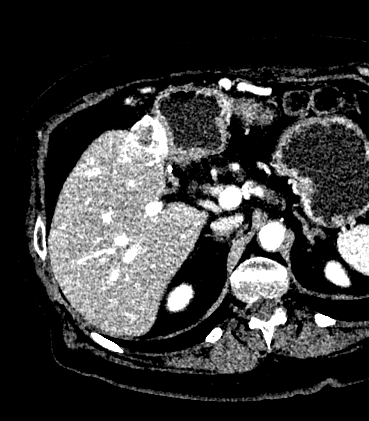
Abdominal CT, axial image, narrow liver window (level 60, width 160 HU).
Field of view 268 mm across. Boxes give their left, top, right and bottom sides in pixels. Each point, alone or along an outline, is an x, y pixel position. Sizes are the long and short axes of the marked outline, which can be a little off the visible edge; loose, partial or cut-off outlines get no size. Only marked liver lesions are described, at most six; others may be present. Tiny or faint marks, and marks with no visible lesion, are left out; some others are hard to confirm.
This slice shows a heterogeneous lesion in the liver, subcapsular. Position: (146, 134).